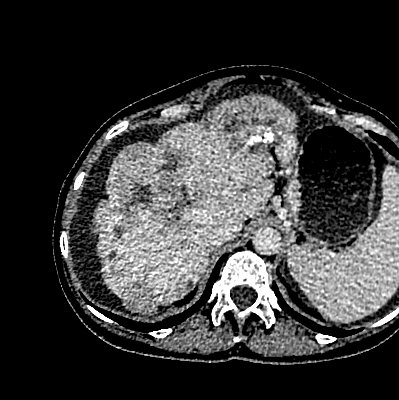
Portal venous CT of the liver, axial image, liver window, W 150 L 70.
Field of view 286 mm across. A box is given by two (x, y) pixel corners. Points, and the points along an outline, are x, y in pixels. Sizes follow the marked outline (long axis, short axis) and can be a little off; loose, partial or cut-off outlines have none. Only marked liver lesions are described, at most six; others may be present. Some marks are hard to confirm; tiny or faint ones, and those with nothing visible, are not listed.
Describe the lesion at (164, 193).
Large mildly hypoattenuating lesion mostly in the right hepatic lobe. Its attenuation is about 75 HU; the adjacent liver is about 90 HU. It enhances only in part, measuring from about 35 to 100 HU. It may consist of adjoining lesions.
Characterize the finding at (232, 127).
Hypoattenuating lesion in the left hepatic lobe. Its attenuation is about 60 HU; the adjacent liver is about 85 HU. It enhances only in part, measuring from about 30 to 90 HU.